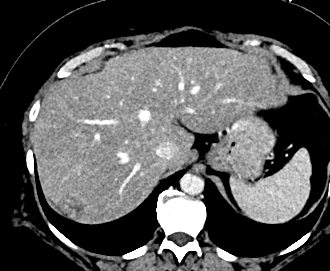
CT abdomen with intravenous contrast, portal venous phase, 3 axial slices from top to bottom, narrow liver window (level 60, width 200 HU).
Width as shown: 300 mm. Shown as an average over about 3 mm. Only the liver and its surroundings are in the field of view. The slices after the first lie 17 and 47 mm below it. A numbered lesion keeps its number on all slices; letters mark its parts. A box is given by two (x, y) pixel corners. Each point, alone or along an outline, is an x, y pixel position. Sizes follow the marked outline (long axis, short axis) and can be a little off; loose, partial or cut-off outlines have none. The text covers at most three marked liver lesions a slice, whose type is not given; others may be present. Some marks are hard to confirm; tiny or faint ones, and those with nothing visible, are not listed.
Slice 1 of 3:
(1) There is a faintly hypoattenuating focal lesion in the right hepatic lobe, posteriorly. It measures about 65 HU against about 75 HU in the liver around it. It lies at (73, 204).
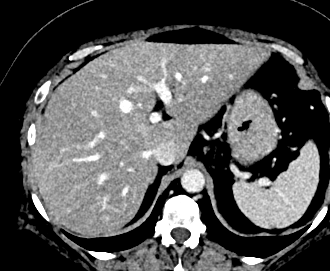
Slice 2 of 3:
No liver lesion is outlined on this slice.
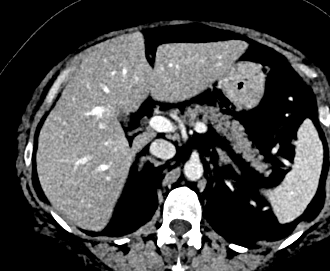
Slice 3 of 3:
No marked lesion here.
Summary: The scan holds one marked liver lesion in the right lobe.